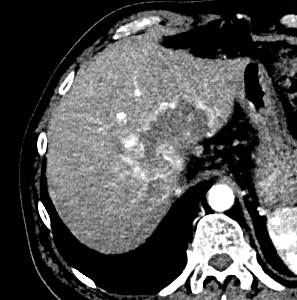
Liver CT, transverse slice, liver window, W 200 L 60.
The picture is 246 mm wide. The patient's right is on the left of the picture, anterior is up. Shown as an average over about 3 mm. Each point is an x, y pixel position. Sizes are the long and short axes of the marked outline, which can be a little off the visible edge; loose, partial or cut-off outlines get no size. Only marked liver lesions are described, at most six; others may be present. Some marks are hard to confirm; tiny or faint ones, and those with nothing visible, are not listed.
One marked liver lesion appears as two separate parts on this slice. (1a) Lobulated hypoattenuating part in the liver, 7.0 x 4.1 cm overall, at (182, 127). (1b) 1.4 x 1.4 cm hypoattenuating part in the right liver lobe, at (155, 189). Part 1a's attenuation is about 55 HU; the adjacent liver is about 85 HU. It may consist of adjoining lesions.